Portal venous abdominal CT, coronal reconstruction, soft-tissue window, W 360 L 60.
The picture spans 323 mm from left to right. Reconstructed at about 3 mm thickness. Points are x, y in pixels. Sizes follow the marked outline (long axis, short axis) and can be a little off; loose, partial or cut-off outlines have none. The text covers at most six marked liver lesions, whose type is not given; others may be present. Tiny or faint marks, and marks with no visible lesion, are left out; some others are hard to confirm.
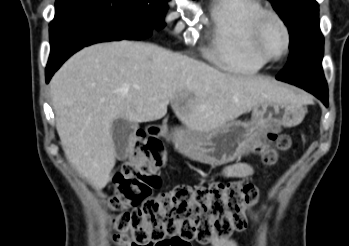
- Findings: Rounded hypoattenuating focal lesion in the left lobe, about 28 x 23 mm.
- Appearance: It is hypoattenuating to the liver parenchyma by about 40 HU (75 versus 115 HU).
- Impression: Rounded hypoattenuating focal lesion in the left lobe, 2.8 cm on this plane.